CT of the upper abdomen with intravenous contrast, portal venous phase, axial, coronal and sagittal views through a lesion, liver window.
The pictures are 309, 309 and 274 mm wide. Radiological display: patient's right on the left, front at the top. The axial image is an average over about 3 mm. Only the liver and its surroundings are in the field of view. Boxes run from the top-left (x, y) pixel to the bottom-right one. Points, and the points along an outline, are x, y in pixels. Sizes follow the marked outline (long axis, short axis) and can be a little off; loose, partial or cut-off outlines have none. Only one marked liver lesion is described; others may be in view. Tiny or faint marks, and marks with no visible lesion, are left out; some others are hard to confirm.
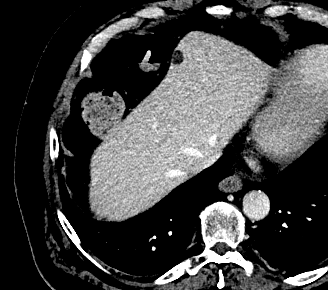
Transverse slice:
A hypoattenuating lesion is seen in the left liver lobe, abutting the liver capsule; it measures about 1.4 x 1.2 cm on this slice. It measures about 10 HU against about 85 HU in the liver around it. It is well circumscribed. Location on the image: (171, 50) to (183, 64).
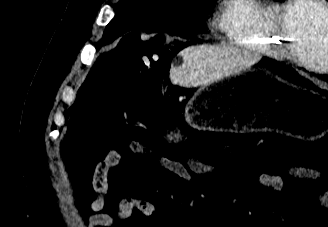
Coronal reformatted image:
1.3 x 1.1 cm. Position: (171, 56) to (183, 67).
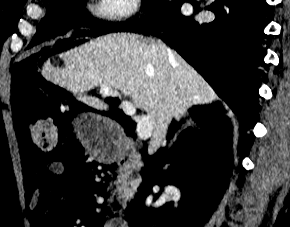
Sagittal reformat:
1.6 x 1.2 cm. Location on the image: (50, 56) to (64, 68).
Summary: The lesion is 1.2 x 1.4 x 1.3 cm in extent (transverse x anteroposterior x craniocaudal), about 1 mL.